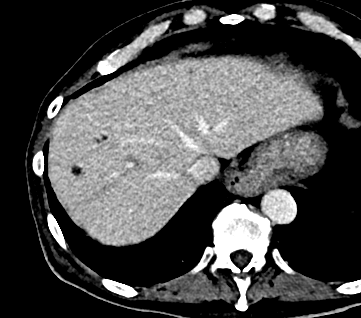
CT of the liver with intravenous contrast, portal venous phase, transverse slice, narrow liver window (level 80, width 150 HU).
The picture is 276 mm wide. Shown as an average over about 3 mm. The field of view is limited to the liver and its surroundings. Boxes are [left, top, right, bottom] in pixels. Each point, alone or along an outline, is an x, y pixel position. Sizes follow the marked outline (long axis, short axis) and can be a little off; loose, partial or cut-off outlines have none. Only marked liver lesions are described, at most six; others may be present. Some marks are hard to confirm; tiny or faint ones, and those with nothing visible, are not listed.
- Findings: Hypoattenuating lesion in the right lobe, about 0.8 cm.
- Position: It lies within [72, 166, 81, 175].
- Impression: Hypoattenuating lesion in the right lobe, 8 mm on this slice.